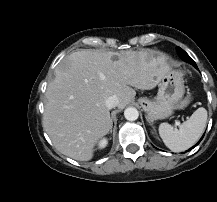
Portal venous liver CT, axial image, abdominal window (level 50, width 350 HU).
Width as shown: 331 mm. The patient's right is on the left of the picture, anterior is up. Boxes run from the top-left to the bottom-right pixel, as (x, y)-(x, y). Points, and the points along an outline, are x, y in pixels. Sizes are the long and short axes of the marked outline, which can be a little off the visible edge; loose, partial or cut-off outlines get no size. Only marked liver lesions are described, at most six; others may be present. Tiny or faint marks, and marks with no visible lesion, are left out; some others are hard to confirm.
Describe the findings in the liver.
At least four marked liver lesions are seen on this slice. (1) Hypoattenuating lesion in the right lobe, anteriorly, at (65, 65). It is larger on the slices below. (2) Ovoid hypoattenuating focal lesion, 24 by 14 mm, in the left hepatic lobe, within (144, 52)-(158, 62). (3) Hypoattenuating lesion, in the left lobe, at (114, 58). This slice passes near its upper end. (4) 6 mm hypoattenuating focal lesion in the left lobe, within (153, 76)-(156, 79). Lesion 4 is too small to characterize.
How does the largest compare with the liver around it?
Lesion 1's attenuation is about 70 HU; the adjacent liver is about 90 HU.